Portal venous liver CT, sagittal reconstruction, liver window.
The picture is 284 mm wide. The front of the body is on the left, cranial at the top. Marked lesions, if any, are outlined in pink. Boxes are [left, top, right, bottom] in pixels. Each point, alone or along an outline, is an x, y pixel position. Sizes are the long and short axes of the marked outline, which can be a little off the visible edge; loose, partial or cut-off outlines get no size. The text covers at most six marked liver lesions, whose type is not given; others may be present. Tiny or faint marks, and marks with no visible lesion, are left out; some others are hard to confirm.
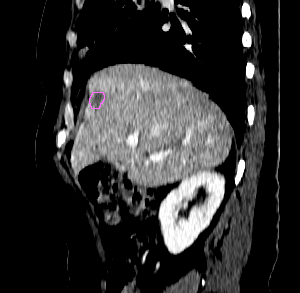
Findings: There is a hypoattenuating focal lesion in the liver, measuring about 16 x 11 mm. It is hypoattenuating to the liver parenchyma by about 35 HU (70 versus 105 HU).
Conclusion: Hypoattenuating focal lesion in the liver, up to 1.6 cm here.